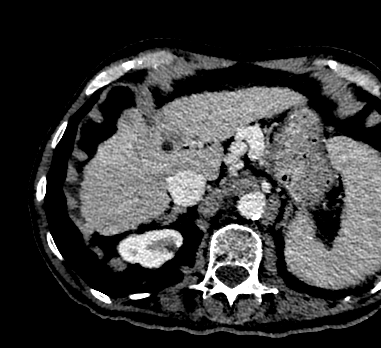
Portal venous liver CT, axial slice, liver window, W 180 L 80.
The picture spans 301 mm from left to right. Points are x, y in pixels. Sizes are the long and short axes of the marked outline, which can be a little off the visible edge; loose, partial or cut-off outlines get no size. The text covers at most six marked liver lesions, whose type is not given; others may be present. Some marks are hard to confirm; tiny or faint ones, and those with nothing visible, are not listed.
This slice shows two marked liver lesions. (1) Poorly enhancing, hypoattenuating focal lesion, in the liver, at (172, 140). It is larger on the slices below. (2) Hypoattenuating focal lesion, 11 x 11 mm, in the right liver lobe, subcapsular, at (128, 118). Lesion 1 is hypoattenuating to the liver parenchyma by about 35 HU (60 versus 95 HU).